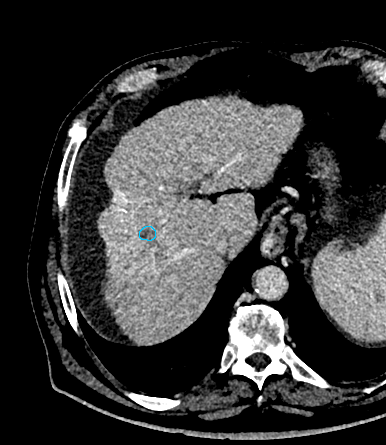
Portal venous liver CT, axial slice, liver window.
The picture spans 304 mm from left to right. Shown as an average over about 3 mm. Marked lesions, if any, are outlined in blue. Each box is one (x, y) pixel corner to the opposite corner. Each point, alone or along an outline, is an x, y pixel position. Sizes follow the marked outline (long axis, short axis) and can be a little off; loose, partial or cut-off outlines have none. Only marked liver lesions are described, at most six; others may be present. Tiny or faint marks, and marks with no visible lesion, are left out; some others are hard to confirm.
A round hypoattenuating lesion is seen in the right liver lobe; it measures about 12 by 10 mm on this slice. It measures about 65 HU against about 100 HU in the liver around it.